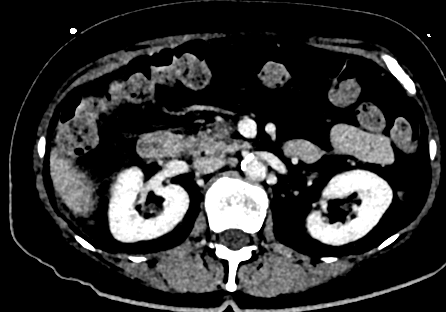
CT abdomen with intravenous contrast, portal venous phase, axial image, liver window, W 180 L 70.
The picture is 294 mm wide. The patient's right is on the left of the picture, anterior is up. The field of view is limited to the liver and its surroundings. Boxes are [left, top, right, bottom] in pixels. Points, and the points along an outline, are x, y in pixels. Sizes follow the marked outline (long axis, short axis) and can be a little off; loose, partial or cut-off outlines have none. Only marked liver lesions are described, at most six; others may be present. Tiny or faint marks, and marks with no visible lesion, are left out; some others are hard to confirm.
Findings: Lesion in the right lobe, posteriorly. It is larger on the slices above. Position: (84, 206).
IMPRESSION: Lesion in the right lobe.